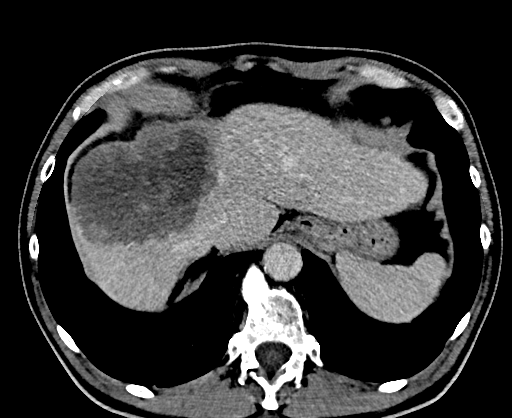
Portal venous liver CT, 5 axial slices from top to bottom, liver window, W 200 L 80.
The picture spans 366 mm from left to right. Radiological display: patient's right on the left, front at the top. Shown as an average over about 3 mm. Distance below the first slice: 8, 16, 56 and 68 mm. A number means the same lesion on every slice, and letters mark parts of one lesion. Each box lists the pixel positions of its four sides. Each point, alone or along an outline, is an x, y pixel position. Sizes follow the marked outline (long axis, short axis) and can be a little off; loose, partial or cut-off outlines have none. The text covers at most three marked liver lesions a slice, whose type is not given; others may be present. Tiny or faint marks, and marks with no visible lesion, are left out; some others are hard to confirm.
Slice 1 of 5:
(1) There is an ovoid poorly enhancing, hypoattenuating lesion mostly in the right hepatic lobe, measuring about 113 x 82 mm. It is hypoattenuating to the liver parenchyma by about 50 HU (45 versus 95 HU). Location on the image: left=71, top=121, right=216, bottom=245.
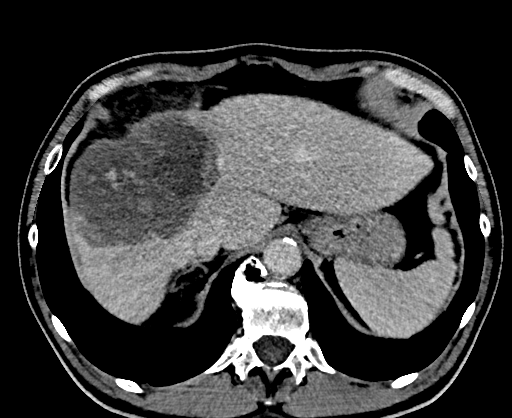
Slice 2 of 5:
(1) This slice shows an oval hypoattenuating, poorly enhancing mass lesion mostly in the right hepatic lobe, about 117 x 87 mm. It is hypoattenuating to the liver parenchyma by about 45 HU (45 versus 90 HU). Location on the image: left=70, top=113, right=217, bottom=246.
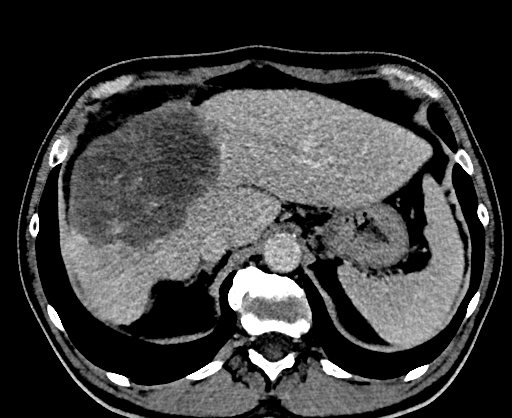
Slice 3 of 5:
(1) This slice shows an ovoid hypoattenuating, poorly enhancing mass lesion mostly in the right hepatic lobe, abutting the liver capsule, about 121 x 86 mm. It is hypoattenuating to the liver parenchyma by about 50 HU (40 versus 90 HU). Its bounding box is left=69, top=107, right=218, bottom=247.
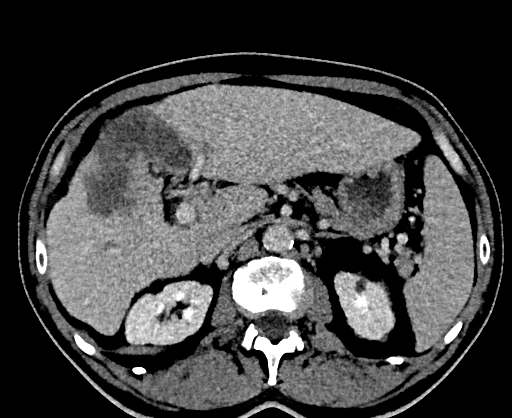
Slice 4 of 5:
(1) There is a lobulated hypoattenuating, poorly enhancing lesion mostly in the right hepatic lobe, measuring about 83 x 53 mm overall. Its attenuation is about 45 HU; the adjacent liver is about 95 HU. It may consist of adjoining lesions. Its outline runs through (140, 110) (151, 112) (176, 133) (190, 151) (190, 164) (184, 169) (172, 169) (150, 161) (140, 163) (131, 183) (136, 198) (135, 205) (127, 213) (114, 212) (108, 216) (101, 215) (89, 207) (83, 180) (85, 175) (97, 167) (95, 146) (106, 125).
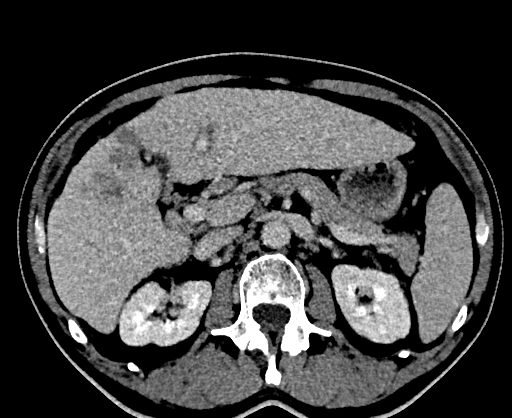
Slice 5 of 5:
(1) There is a hypoattenuating mass in the right lobe. It is larger on the slices above. It is hypoattenuating to the liver parenchyma by about 25 HU (70 versus 95 HU). It could be a cluster of lesions or two adjacent lesions that have merged. Location on the image: (124, 159).
Impression: One marked liver lesion is seen on these slices in the right lobe. It has a longest axial diameter of 122 mm over all slices, spans 115 mm from top to bottom and holds about 540 mL.